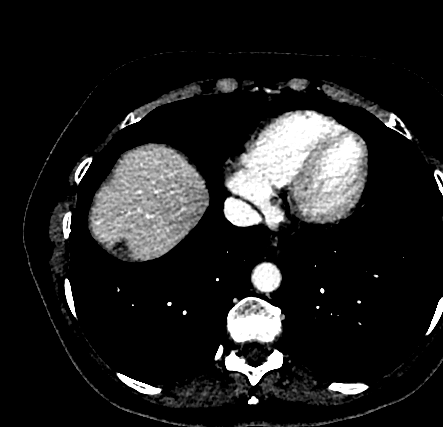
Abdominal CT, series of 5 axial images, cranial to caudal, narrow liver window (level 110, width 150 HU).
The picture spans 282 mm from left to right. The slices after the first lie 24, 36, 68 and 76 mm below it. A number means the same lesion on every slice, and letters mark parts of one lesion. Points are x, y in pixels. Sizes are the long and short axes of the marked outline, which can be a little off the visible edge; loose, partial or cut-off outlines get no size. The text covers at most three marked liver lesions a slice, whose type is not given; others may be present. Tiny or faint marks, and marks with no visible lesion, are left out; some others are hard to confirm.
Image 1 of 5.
(1) This slice shows a rounded hypoattenuating focal lesion in the right lobe, about 13 x 12 mm. Its attenuation is about 60 HU; the adjacent liver is about 130 HU. It is well defined. It lies at (121, 249).
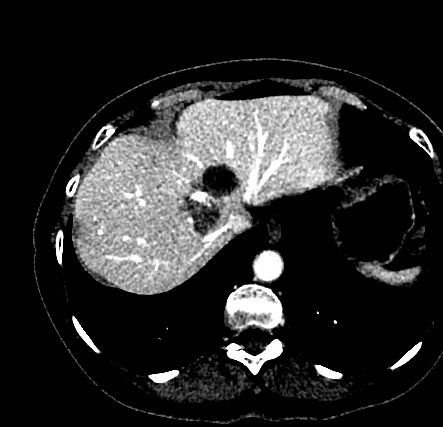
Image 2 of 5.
This slice shows two marked areas that join into one lesion outside it. (2a) Round hypoattenuating part, 22 x 20 mm, in the liver, at (217, 181). (2b) 23 x 21 mm hypoattenuating part in the liver, at (206, 215).
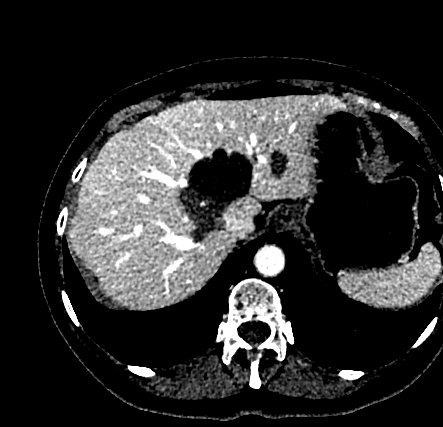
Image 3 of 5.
Two focal liver lesions are marked on this slice. (2) Hypoattenuating focal lesion, 61 x 38 mm, in the liver, at (214, 183). (3) 17 x 12 mm oval hypoattenuating lesion in the left lobe, at (278, 161). Lesion 2 is heterogeneous. It is well circumscribed.
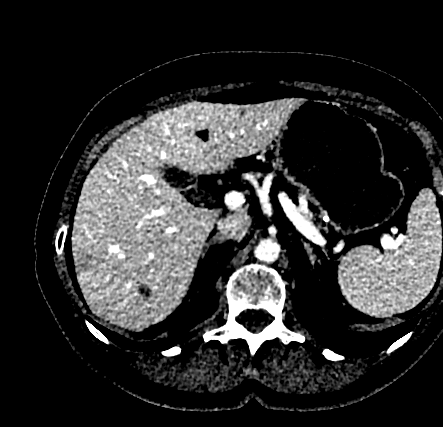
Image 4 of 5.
At least two marked liver lesions are seen on this slice. (4) Hypoattenuating focal lesion, in the right lobe, at (88, 259). (5) Hypoattenuating lesion, 8 x 6 mm, in the right hepatic lobe, posteriorly, at (144, 291).
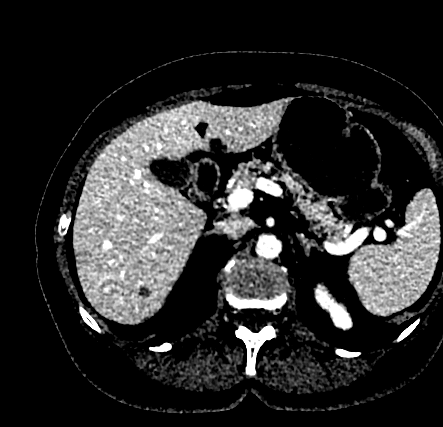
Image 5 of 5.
This slice shows two marked liver lesions. (6) Hypoattenuating focal lesion, 10 x 8 mm, in the liver, subcapsular, at (215, 144). (5) Hypoattenuating lesion, 8 x 6 mm, in the right lobe, posteriorly, at (144, 291). Lesion 6's margin is well defined.
Summary: Six marked liver lesions are seen on these slices in both lobes. The largest has a longest axial diameter of 62 mm over all slices, spans 34 mm from top to bottom and holds about 34 mL.